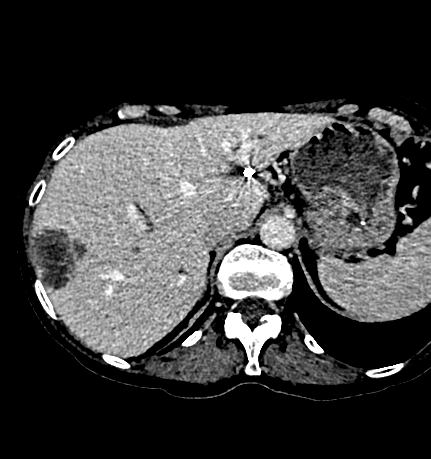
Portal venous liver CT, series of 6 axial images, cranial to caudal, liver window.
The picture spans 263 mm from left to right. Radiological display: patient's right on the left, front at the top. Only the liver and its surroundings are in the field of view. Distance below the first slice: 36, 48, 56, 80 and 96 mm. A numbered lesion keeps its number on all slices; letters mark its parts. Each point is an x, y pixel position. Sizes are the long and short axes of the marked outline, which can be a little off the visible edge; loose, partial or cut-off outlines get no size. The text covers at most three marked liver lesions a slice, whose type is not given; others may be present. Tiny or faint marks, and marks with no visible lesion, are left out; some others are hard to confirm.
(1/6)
(1) This slice shows a poorly enhancing, hypoattenuating lesion in the right lobe, about 3.7 x 3.2 cm. It is hypoattenuating to the liver parenchyma by about 55 HU (45 versus 100 HU).
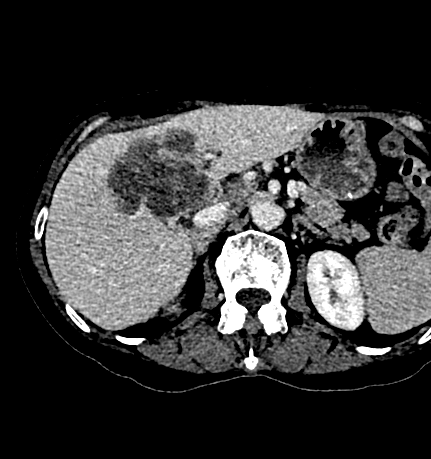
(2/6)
(2) Hypoattenuating mass lesion in the liver, about 6.4 x 5.8 cm. It is hypoattenuating to the liver parenchyma by about 55 HU (45 versus 100 HU). It enhances only in part, measuring from about 25 to 80 HU.
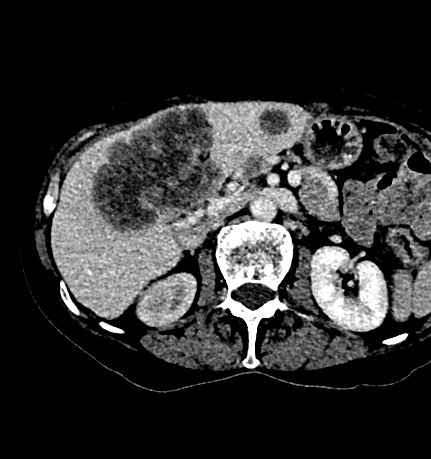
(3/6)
Two marked liver lesions are seen on this slice. (2) Hypoattenuating, poorly enhancing mass lesion, 9.0 x 6.6 cm, mainly in the right lobe, at (164, 169). (3) 1.9 x 1.8 cm rounded poorly enhancing, hypoattenuating lesion in the left hepatic lobe, at (273, 122). Lesion 2 is hypoattenuating to the liver parenchyma by about 60 HU (40 versus 100 HU).
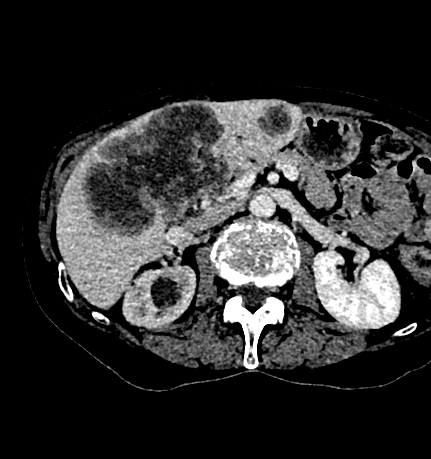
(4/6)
This slice shows at least two marked liver lesions. (2) Hypoattenuating lesion, 9.7 x 7.0 cm, mostly in the right hepatic lobe, at (167, 166). (3) 2.1 x 2.0 cm round hypoattenuating, poorly enhancing lesion in the left hepatic lobe, at (276, 121). Lesion 2 is hypoattenuating to the liver parenchyma by about 65 HU (35 versus 100 HU). It is partially enhancing, ranging from about 15 to 70 HU.
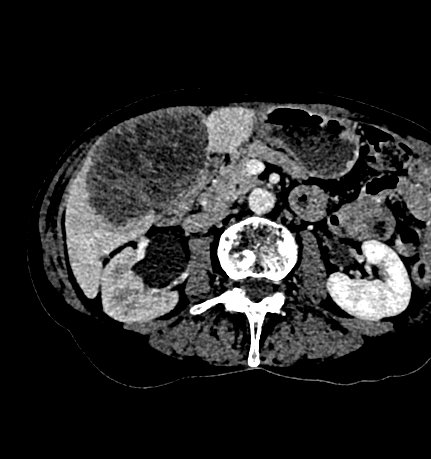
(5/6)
(2) Ovoid hypoattenuating, poorly enhancing mass lesion mainly in the right lobe, subcapsular, about 8.9 x 6.2 cm. It is hypoattenuating to the liver parenchyma by about 55 HU (40 versus 95 HU).
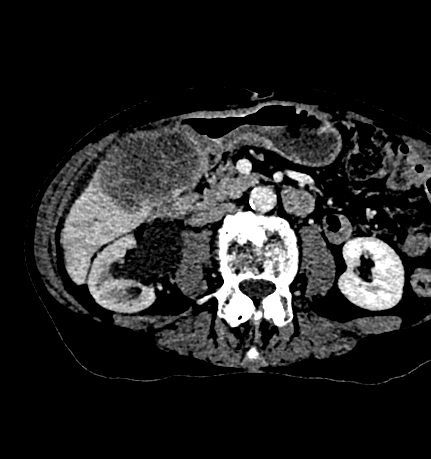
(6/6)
(2) This slice shows an ovoid poorly enhancing, hypoattenuating lesion mainly in the right lobe, about 6.6 x 4.2 cm. It is hypoattenuating to the liver parenchyma by about 40 HU (50 versus 90 HU).
IMPRESSION: Three marked liver lesions are seen on these slices in both lobes. The largest has a longest axial diameter of 98 mm over all slices, spans 89 mm from top to bottom and holds about 270 mL.